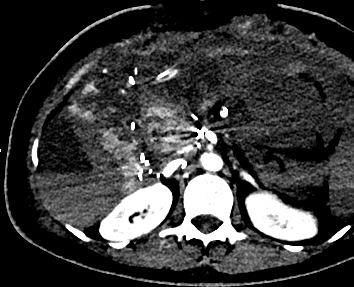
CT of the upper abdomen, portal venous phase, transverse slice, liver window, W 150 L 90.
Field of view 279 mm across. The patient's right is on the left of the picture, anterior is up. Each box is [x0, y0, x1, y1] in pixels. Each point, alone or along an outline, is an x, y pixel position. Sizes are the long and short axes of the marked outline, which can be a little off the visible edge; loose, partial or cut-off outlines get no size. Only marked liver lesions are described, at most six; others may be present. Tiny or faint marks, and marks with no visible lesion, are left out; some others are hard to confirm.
Findings: This slice shows two marked areas that join into one lesion outside it. (1a) Large part in the right hepatic lobe, at (83, 174). (1b) Part, mainly in the right lobe, at (110, 99).